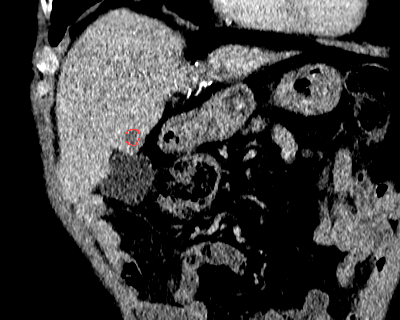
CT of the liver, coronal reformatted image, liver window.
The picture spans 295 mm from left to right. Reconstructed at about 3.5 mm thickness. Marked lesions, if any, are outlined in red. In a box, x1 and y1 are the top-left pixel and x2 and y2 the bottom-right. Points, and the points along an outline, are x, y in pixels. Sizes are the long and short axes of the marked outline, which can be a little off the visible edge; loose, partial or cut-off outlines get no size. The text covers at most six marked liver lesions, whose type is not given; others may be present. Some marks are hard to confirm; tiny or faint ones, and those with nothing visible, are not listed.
{"findings": "Rounded hypoattenuating lesion in the liver, about 1.1 x 1.0 cm.", "appearance": "It is hypoattenuating to the liver parenchyma by about 30 HU (40 versus 70 HU).", "impression": "Rounded hypoattenuating lesion, 1.1 cm, in the liver."}